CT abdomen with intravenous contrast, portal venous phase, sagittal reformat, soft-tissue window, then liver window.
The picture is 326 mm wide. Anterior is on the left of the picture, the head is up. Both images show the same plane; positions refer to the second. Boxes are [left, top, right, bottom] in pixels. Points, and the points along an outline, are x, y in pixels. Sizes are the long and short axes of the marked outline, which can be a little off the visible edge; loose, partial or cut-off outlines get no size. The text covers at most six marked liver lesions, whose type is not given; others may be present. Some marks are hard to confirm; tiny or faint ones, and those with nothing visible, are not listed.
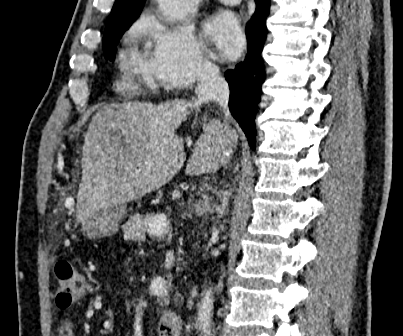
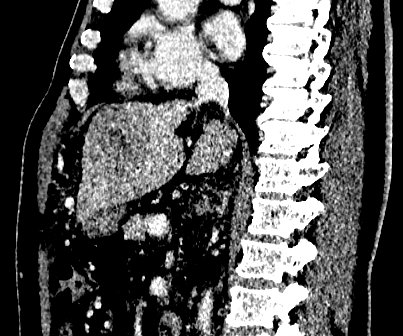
There is a hypoattenuating lesion in the left hepatic lobe, measuring about 68 x 55 mm. It is hypoattenuating to the liver parenchyma by about 20 HU (80 versus 100 HU). Location on the image: [85, 105, 151, 180].